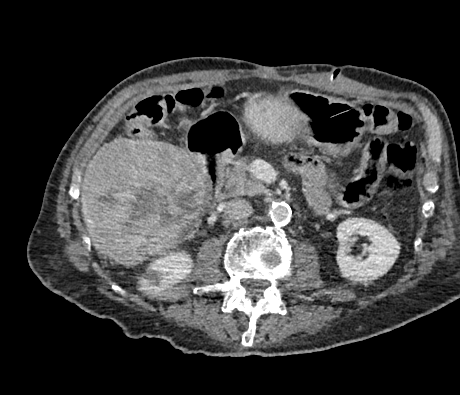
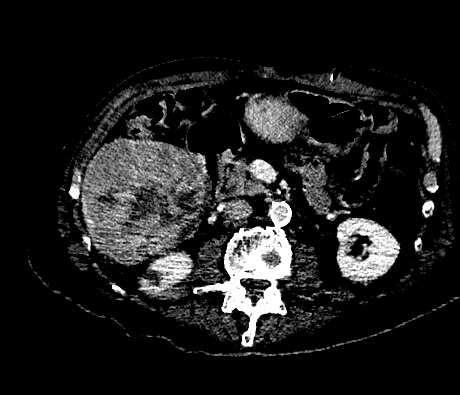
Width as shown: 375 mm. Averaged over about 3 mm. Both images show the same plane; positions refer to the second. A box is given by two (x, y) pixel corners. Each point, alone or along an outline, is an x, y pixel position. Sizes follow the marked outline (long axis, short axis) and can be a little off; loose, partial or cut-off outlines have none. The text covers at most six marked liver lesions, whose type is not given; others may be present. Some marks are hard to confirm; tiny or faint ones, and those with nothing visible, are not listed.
Liver CT, portal venous phase, transverse slice, shown in an abdominal window and a narrow liver window.
There is a round mass mainly in the right lobe, subcapsular, measuring about 107 x 94 mm. It is partially enhancing, ranging from about 30 to 110 HU. It lies within (83, 136)-(204, 254).